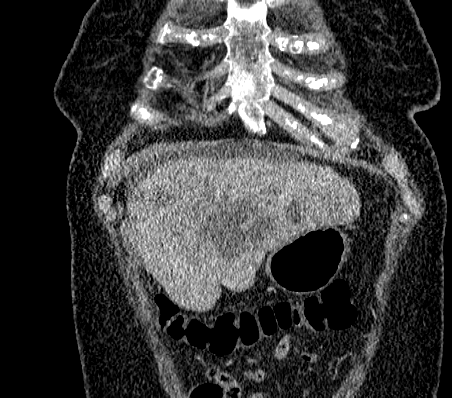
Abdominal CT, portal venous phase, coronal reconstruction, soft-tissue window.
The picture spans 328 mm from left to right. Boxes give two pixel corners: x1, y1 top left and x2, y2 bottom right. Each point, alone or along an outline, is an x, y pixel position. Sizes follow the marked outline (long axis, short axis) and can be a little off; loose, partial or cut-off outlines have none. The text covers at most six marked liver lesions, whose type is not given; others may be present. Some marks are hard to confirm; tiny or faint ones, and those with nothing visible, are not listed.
FINDINGS: This plane shows at least two marked liver lesions. (1) Large hypoattenuating lesion mainly in the left lobe, at (231, 225). (2) Hypoattenuating lesion, 1.8 x 1.5 cm, in the left liver lobe, outline 292,201 303,202 305,206 303,219 298,223 292,223 286,218 286,208. Lesion 1 is hypoattenuating to the liver parenchyma by about 40 HU (45 versus 85 HU). It is partially enhancing, ranging from about 5 to 95 HU. It could be a cluster of lesions or two adjacent lesions that have merged.
Summary: Multiple liver lesions in the left lobe.